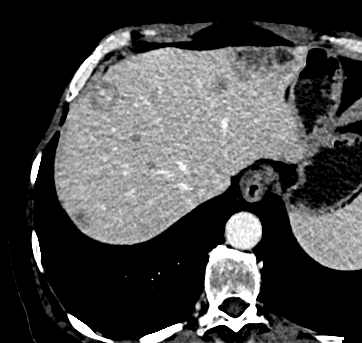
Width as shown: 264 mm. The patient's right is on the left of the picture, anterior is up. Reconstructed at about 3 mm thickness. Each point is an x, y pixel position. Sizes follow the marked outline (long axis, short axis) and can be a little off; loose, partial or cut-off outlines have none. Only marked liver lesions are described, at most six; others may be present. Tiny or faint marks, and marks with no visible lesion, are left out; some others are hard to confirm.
Portal venous abdominal CT, transverse slice, narrow liver window (level 80, width 150 HU).
FINDINGS: Six marked liver lesions are seen on this slice. (1) 45 x 24 mm oval hypoattenuating mass in the left hepatic lobe, abutting the liver capsule, at (250, 63). (2) 23 x 22 mm round faintly hypoattenuating lesion mostly in the right hepatic lobe, at (103, 96). (3) 9 mm hypoattenuating focal lesion in the left liver lobe, at (221, 85). (4) 6 mm hypoattenuating lesion in the liver, at (135, 138). (5) Hypoattenuating lesion, in the liver, at (151, 166). This slice passes near its lower end. (6) Hypoattenuating lesion, in the right hepatic lobe, at (79, 217). At this size, lesions 3 and 4 are too small to characterize. Lesion 1's attenuation is about 65 HU; the adjacent liver is about 100 HU. It is partially enhancing, ranging from about 30 to 95 HU.
Summary: Six liver lesions in both lobes, the largest 4.5 cm on this slice. All are hypoattenuating to the liver.